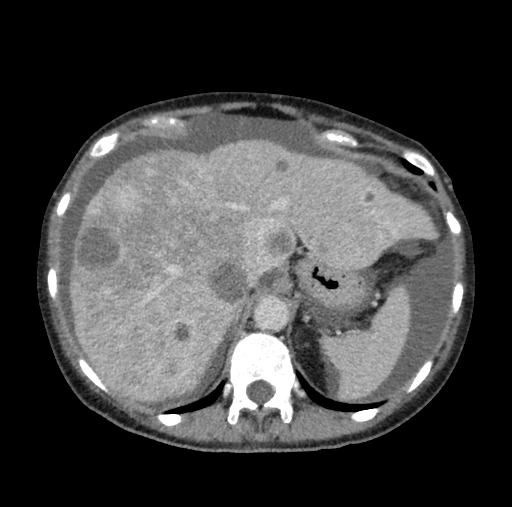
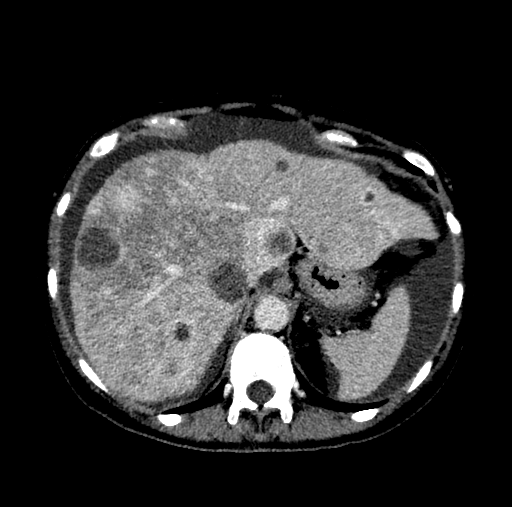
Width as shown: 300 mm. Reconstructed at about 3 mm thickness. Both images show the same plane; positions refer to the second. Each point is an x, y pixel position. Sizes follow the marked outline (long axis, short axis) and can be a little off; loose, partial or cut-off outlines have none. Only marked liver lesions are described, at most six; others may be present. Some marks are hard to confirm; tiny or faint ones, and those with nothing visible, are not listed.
Liver CT with intravenous contrast, portal venous phase, axial image, shown in an abdominal window and a narrow liver window.
Findings: At least eight marked liver lesions are seen on this slice. (1) 27 by 26 mm rounded poorly enhancing, hypoattenuating lesion in the right hepatic lobe, at (97, 248). (2) 25 by 22 mm rounded hypoattenuating, poorly enhancing lesion in the liver, at (228, 281). (3) 15 by 14 mm round hypoattenuating, poorly enhancing lesion in the liver, at (280, 243). (4) Rounded hypoattenuating lesion in the right lobe, at (182, 333). This slice passes near its upper end. (5) Faintly hypoattenuating focal lesion, in the liver, at (134, 175). This slice passes near its lower end. (6) 8 mm hypoattenuating lesion in the left liver lobe, at (281, 165). At this size, lesion 6 is too small to characterize. Lesion 1 is hypoattenuating to the liver parenchyma by about 45 HU (35 versus 80 HU).
Summary: Multiple liver lesions in both lobes, up to 2.7 cm here. All are hypoattenuating to the liver.